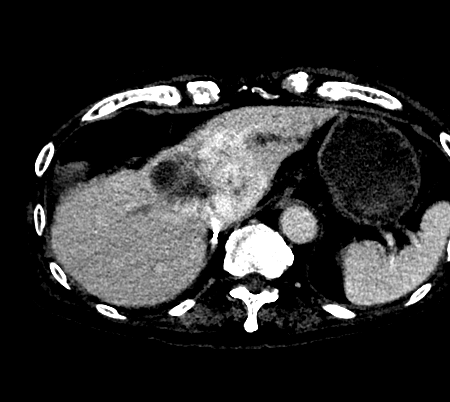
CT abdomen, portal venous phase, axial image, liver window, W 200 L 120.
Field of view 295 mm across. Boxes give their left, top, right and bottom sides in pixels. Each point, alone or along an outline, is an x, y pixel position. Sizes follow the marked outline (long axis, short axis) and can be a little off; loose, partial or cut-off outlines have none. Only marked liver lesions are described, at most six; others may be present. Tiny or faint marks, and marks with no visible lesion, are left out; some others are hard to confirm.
FINDINGS: This slice shows a rounded mass lesion with heterogeneous enhancement in the liver, about 74 x 63 mm. It ranges from about 50 to 195 HU. Outline: (210, 131) (228, 131) (237, 135) (257, 155) (263, 170) (263, 184) (257, 200) (242, 216) (232, 220) (218, 222) (210, 226) (191, 226) (182, 222) (175, 215) (170, 203) (155, 189) (151, 180) (151, 171) (158, 162) (178, 154) (184, 154) (188, 146) (196, 138).
IMPRESSION: Rounded mass lesion with heterogeneous enhancement in the liver, up to 7.4 cm here.